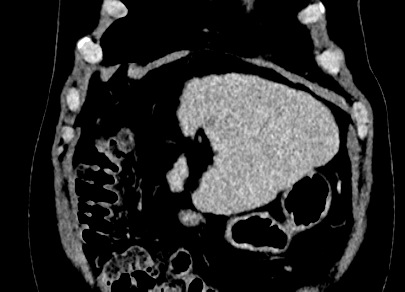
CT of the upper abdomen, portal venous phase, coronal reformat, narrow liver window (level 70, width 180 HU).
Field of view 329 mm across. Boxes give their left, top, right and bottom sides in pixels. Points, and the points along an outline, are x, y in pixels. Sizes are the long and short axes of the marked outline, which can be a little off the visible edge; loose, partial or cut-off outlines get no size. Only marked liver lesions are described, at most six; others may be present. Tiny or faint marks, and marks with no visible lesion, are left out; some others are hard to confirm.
On this image: A rounded hypoattenuating lesion is seen in the left liver lobe; it measures about 11 by 10 mm on this plane. It measures about 70 HU against about 100 HU in the liver around it. Position: left=204, top=114, right=215, bottom=128.
Conclusion: Rounded hypoattenuating lesion in the left liver lobe, up to 1.1 cm here.